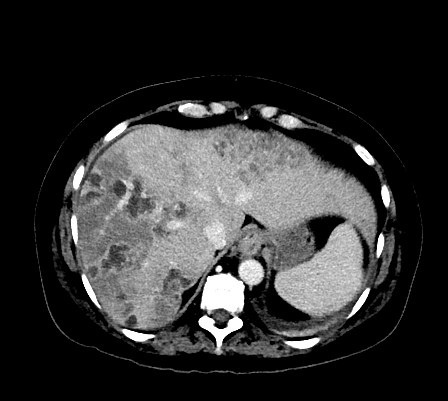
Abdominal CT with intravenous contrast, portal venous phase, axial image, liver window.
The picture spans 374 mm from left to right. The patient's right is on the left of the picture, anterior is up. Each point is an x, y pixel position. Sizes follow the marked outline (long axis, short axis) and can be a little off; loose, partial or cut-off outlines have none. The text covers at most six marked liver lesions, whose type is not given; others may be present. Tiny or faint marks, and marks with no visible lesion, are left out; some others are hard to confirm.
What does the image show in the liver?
At least five marked liver lesions are seen on this slice. (1) Large hypoattenuating lesion, mainly in the right lobe, at (132, 234). (2) Large lobulated slightly hypoattenuating lesion, in the left hepatic lobe, at (270, 151). (3) Hypoattenuating mass lesion, in the liver, subcapsular, at (175, 283). (4) Hypoattenuating, poorly enhancing lesion, in the liver, at (178, 210). (5) 11 x 9 mm rounded hypoattenuating focal lesion in the right liver lobe, posteriorly, at (131, 322).
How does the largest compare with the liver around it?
Lesion 1's attenuation is about 50 HU; the adjacent liver is about 75 HU. It is partially enhancing, ranging from about 15 to 75 HU. It may consist of adjoining lesions.